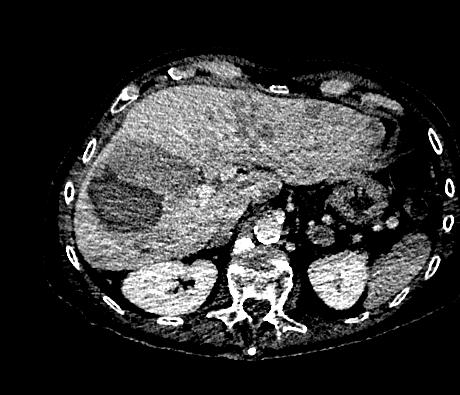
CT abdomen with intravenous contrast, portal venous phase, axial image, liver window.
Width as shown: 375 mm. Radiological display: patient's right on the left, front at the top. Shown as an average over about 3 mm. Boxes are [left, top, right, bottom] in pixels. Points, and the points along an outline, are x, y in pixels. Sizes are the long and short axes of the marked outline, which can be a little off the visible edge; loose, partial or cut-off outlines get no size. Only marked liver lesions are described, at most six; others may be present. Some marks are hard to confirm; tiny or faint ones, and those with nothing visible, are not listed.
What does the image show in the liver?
This slice shows at least four marked areas, which belong to at least three liver lesions. (1) 94 by 77 mm hypoattenuating mass mostly in the right hepatic lobe, within [87, 140, 199, 233]. (2a) Hypoattenuating part, in the left lobe, at (255, 122). (2b) Hypoattenuating part, 14 by 12 mm, in the left lobe, within [305, 105, 320, 118]. (3) Hypoattenuating focal lesion, 13 by 9 mm, in the left hepatic lobe, subcapsular, within [368, 121, 382, 132].
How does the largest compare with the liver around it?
Lesion 1 is hypoattenuating to the liver parenchyma by about 40 HU (70 versus 110 HU).